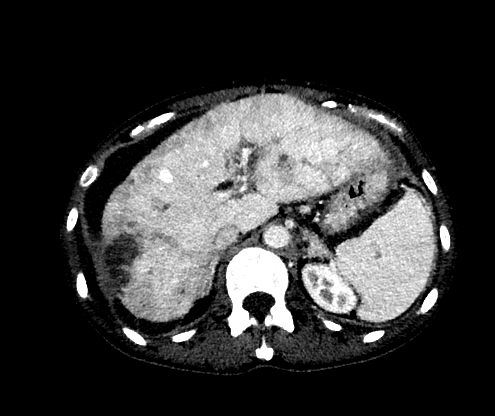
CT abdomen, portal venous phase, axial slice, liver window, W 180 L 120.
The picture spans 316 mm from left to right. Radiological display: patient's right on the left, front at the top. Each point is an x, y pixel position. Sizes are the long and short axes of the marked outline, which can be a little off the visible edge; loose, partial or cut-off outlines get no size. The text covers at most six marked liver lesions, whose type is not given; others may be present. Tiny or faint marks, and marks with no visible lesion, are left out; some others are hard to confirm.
Findings: This slice shows three marked areas, which belong to two liver lesions. (1a) Hypoattenuating part in the right lobe, at (117, 257). (2) 19 by 13 mm oval hypoattenuating lesion in the liver, at (284, 166). (1b) Hypoattenuating part, in the right hepatic lobe, at (121, 221). Part 1a's attenuation is about 65 HU; the adjacent liver is about 150 HU. It shows heterogeneous contrast enhancement, from about 40 to 110 HU.
IMPRESSION: Multiple liver lesions. All are hypoattenuating to the liver.